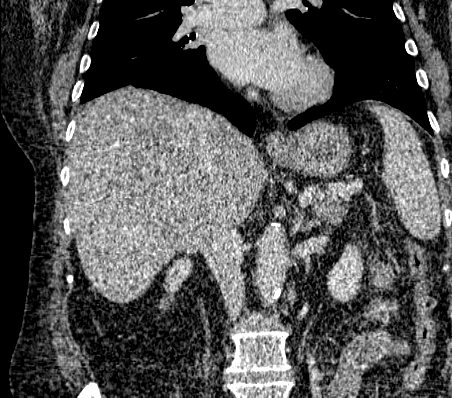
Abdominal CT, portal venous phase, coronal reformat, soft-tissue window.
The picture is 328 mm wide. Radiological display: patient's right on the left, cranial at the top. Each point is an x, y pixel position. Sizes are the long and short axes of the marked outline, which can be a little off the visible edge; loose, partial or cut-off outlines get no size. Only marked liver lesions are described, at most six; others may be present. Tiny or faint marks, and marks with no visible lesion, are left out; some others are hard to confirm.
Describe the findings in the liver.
There is a heterogeneously enhancing lesion in the right lobe.
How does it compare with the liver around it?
It enhances only in part, measuring from about 20 to 125 HU. Its outline is notched, as when neighboring lesions touch.
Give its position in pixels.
It lies at (149, 137).